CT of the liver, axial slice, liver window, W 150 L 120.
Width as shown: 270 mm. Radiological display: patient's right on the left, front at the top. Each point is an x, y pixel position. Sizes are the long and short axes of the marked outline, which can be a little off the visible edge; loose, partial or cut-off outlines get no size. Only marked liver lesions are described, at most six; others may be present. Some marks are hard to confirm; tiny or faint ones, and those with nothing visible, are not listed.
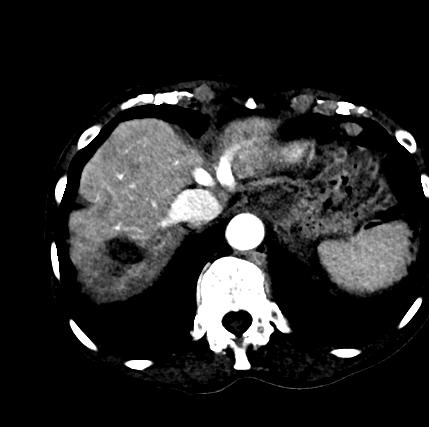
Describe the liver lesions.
This slice shows a hypoattenuating lesion in the right hepatic lobe, about 27 x 25 mm.
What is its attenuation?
It measures about 50 HU against about 115 HU in the liver around it.